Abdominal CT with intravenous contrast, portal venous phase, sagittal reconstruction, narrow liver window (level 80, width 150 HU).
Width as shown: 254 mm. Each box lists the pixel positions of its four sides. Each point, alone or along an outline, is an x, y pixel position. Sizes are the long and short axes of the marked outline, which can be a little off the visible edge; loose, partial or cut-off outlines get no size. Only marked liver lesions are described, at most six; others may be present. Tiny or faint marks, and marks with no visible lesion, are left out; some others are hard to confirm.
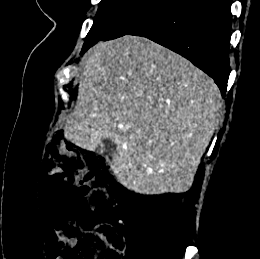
There is a poorly enhancing, hypoattenuating focal lesion in the right liver lobe, measuring about 23 x 18 mm. It measures about 45 HU against about 100 HU in the liver around it. Its edge follows (107, 138) (115, 144) (115, 153) (111, 161) (108, 161) (103, 155) (102, 152) (99, 149) (97, 149) (98, 147) (101, 147) (104, 144) (103, 141).